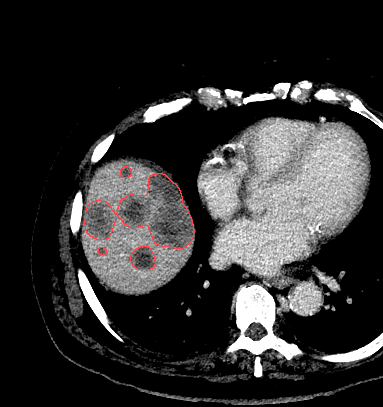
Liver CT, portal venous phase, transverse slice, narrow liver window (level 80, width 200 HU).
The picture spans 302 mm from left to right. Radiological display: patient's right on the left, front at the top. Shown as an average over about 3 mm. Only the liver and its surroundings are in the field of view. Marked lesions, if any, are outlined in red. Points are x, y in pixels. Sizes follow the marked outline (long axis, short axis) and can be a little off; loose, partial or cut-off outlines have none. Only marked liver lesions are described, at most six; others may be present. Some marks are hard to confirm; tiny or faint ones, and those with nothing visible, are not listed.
This slice shows five marked areas, which belong to four liver lesions. (1a) Lobulated poorly enhancing, hypoattenuating part mainly in the right lobe, subcapsular, 6.3 x 4.8 cm overall, at (162, 210). (1b) 3.0 x 2.4 cm hypoattenuating part in the right lobe, at (100, 218). (2) Rounded poorly enhancing, hypoattenuating focal lesion, 1.9 x 1.8 cm, in the right liver lobe, at (142, 258). (3) Hypoattenuating lesion, 0.8 cm, in the right hepatic lobe, at (125, 172). (4) Hypoattenuating lesion, 0.6 cm, in the right liver lobe, at (102, 251). Lesions 3 and 4 are too small to characterize. Part 1a measures about 55 HU against about 100 HU in the liver around it. It could be a cluster of lesions or two adjacent lesions that have merged.